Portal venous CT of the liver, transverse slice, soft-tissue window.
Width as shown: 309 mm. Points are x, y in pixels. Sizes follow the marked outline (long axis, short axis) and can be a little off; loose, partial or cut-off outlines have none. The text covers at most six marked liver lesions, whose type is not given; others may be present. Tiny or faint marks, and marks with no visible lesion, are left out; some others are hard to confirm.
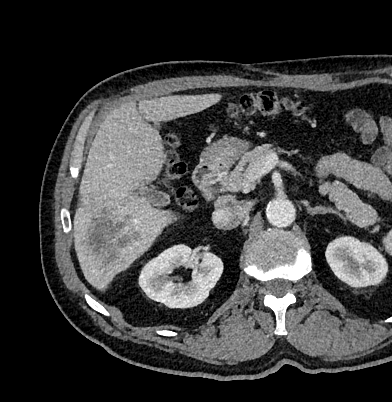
FINDINGS: Hypoattenuating lesion in the right liver lobe, about 45 x 41 mm. Its attenuation is about 60 HU; the adjacent liver is about 115 HU.
Summary: Hypoattenuating lesion in the right liver lobe, up to 4.5 cm here.